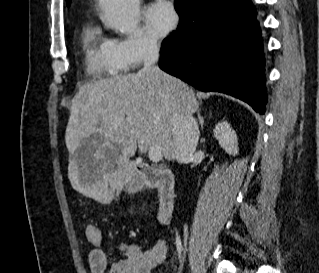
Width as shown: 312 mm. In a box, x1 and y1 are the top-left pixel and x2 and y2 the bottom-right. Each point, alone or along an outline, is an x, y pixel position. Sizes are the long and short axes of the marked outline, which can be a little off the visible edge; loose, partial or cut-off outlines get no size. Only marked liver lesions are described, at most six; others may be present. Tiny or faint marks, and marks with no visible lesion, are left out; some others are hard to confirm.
Portal venous CT of the liver, sagittal reconstruction, soft-tissue window.
This plane shows at least two marked liver lesions. (1) Poorly enhancing, hypoattenuating lesion, 5.5 x 4.6 cm, mainly in the left lobe, outline 95,131 100,132 110,139 120,143 122,146 121,155 118,161 117,169 109,173 105,173 102,176 102,179 96,183 91,185 84,185 78,179 76,167 71,159 71,155 79,144 80,138. (2) 0.4 cm hypoattenuating focal lesion in the left liver lobe, within x1=97 y1=123 x2=100 y2=126. At this size, lesion 2 is too small to characterize. Lesion 1 measures about 35 HU against about 80 HU in the liver around it.